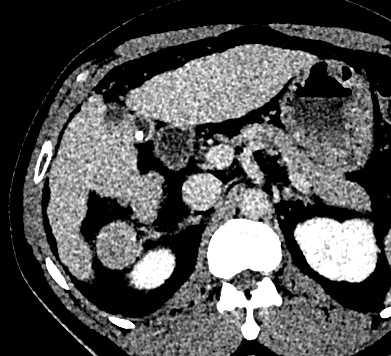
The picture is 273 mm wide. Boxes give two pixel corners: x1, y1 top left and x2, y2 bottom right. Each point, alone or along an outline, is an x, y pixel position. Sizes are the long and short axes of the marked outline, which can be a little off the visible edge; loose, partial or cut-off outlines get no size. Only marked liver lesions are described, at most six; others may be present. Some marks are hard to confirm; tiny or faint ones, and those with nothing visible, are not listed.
CT of the liver, axial image, liver window.
This slice shows two marked liver lesions. (1) Round mildly hypoattenuating lesion, 3.4 x 3.0 cm, in the right liver lobe, toward the back, within x1=96 y1=221 x2=136 y2=267. (2) 1.7 x 1.5 cm rounded hypoattenuating focal lesion in the right lobe, anteriorly, subcapsular, within x1=104 y1=105 x2=125 y2=125. Lesion 1 is hypoattenuating to the liver parenchyma by about 15 HU (80 versus 95 HU).